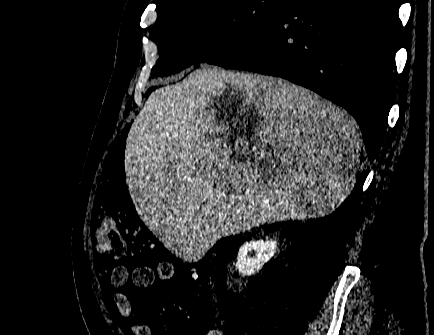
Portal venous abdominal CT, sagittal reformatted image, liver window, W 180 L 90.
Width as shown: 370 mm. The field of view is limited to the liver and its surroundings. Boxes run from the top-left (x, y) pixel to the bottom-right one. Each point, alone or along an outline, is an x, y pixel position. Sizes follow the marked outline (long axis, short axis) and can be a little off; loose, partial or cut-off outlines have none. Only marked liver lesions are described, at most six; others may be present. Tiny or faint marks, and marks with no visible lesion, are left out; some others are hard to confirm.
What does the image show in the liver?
Large hypoattenuating lesion in the right liver lobe, abutting the liver capsule.
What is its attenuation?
It measures about 70 HU against about 100 HU in the liver around it. It enhances only in part, measuring from about 30 to 100 HU.
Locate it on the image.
It lies at (296, 145).